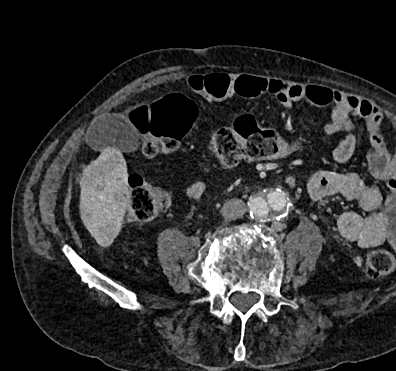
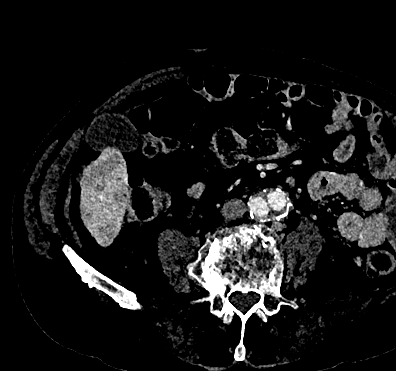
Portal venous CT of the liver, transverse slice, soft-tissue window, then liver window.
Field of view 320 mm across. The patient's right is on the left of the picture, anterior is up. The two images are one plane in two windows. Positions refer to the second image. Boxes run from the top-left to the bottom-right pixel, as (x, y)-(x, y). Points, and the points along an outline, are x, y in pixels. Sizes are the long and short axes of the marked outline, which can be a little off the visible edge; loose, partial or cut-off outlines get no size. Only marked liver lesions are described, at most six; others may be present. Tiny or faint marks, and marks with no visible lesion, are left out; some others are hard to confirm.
Findings: There are three marked areas on this slice; they are parts of two liver lesions. (1a) Hypoattenuating part, in the right hepatic lobe, subcapsular, at (96, 175). It is larger on the slices above. (2) Hypoattenuating lesion, in the right hepatic lobe, subcapsular, at (106, 234). (1b) Hypoattenuating part in the right lobe, at (120, 196). This slice passes near its lower end. Part 1a is hypoattenuating to the liver parenchyma by about 25 HU (75 versus 100 HU).
Impression: Multiple liver lesions in the right lobe. All are hypoattenuating to the liver.